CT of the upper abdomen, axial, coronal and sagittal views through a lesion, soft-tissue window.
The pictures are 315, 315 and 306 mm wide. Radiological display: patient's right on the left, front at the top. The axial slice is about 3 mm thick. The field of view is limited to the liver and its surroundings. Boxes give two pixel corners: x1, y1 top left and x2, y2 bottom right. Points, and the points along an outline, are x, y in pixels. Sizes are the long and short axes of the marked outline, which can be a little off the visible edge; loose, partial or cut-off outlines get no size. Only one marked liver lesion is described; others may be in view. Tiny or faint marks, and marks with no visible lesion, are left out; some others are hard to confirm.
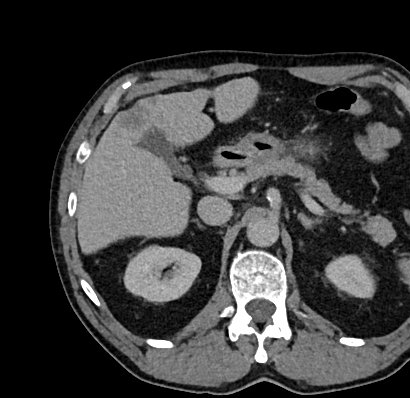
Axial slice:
An oval hypoattenuating lesion is seen mostly in the right hepatic lobe, subcapsular; it measures about 2.6 x 1.6 cm on this slice. It measures about 50 HU against about 80 HU in the liver around it. Location on the image: x1=117 y1=105 x2=148 y2=129.
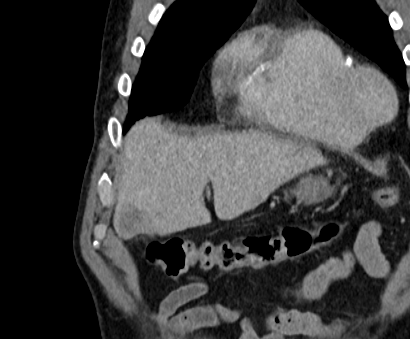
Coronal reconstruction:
2.5 x 2.1 cm. Location on the image: x1=118 y1=203 x2=149 y2=230.
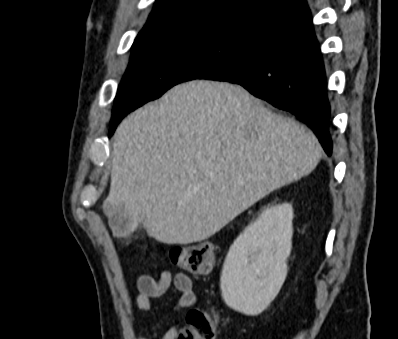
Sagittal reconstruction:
2.4 x 1.7 cm. Position: x1=106 y1=204 x2=130 y2=230.
IMPRESSION: The lesion has a longest axial diameter of 26 mm over all slices, spans 22 mm from top to bottom and holds about 4.8 mL.